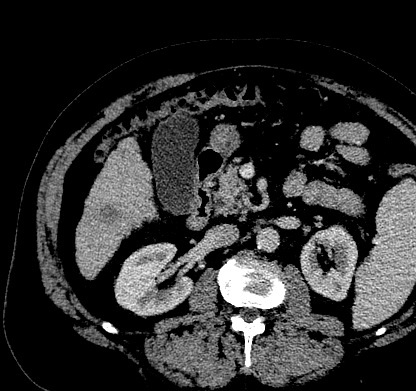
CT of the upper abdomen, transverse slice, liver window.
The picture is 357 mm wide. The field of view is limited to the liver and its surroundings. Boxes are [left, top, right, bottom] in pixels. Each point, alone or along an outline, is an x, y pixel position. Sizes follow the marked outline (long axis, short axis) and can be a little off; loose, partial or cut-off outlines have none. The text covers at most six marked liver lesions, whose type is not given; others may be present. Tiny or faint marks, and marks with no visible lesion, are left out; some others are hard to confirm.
This slice shows two marked liver lesions. (1) Oval hypoattenuating focal lesion in the right lobe, at (109, 214). It is larger on the slices above. (2) Hypoattenuating lesion, in the right liver lobe, at (123, 151). This slice passes near its lower end. Lesion 1's attenuation is about 50 HU; the adjacent liver is about 75 HU.